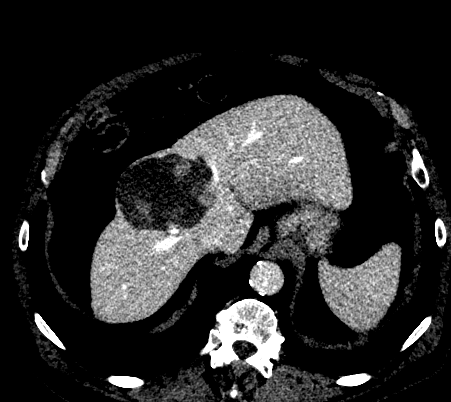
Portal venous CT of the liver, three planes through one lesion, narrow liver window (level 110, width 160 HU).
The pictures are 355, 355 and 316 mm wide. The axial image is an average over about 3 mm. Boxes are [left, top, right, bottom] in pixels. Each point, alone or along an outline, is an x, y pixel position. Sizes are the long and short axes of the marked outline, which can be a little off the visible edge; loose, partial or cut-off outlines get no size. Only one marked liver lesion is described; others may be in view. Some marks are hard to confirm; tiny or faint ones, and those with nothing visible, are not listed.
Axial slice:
There is an ovoid hypoattenuating lesion in the liver, subcapsular, measuring about 79 x 60 mm. Its attenuation is about 45 HU; the adjacent liver is about 130 HU. It enhances only in part. Its margin is well defined. Location on the image: [116, 154, 213, 230].
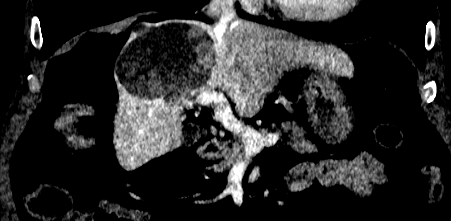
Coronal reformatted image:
81 x 68 mm. Position: [116, 22, 214, 104].
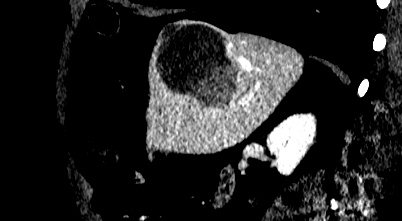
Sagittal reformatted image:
78 x 59 mm. It lies within [156, 23, 236, 106].
Conclusion: The lesion has a longest axial diameter of 79 mm over all slices, spans 70 mm from top to bottom and holds about 170 mL.